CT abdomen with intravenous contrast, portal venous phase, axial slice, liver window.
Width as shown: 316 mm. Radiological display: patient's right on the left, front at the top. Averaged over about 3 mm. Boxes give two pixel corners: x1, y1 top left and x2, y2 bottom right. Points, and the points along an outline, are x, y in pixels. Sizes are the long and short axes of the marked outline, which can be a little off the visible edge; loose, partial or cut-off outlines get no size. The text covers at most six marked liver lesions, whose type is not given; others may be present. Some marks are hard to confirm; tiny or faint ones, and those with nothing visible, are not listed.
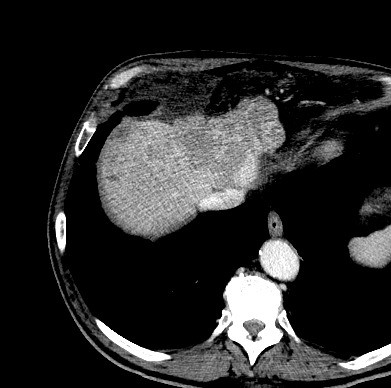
- Findings: Two focal liver lesions are marked on this slice. (1) Large lobulated faintly hypoattenuating lesion mostly in the left hepatic lobe, subcapsular, at (223, 152). (2) 0.3 cm hypoattenuating focal lesion in the right liver lobe, within x1=112 y1=177 x2=115 y2=179. At this size, lesion 2 is too small to characterize.
- Appearance: Lesion 1 is hypoattenuating to the liver parenchyma by about 15 HU (70 versus 85 HU). It could be a cluster of lesions or two adjacent lesions that have merged.
- Impression: Multiple liver lesions in both lobes.